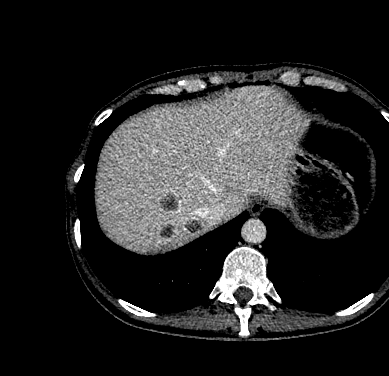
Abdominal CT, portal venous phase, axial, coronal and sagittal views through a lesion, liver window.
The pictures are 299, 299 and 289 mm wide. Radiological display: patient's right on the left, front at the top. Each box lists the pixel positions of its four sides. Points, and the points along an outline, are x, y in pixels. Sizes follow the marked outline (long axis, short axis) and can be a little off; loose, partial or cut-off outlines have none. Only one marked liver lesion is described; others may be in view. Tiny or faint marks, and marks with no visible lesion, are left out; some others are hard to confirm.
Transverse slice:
A poorly enhancing, hypoattenuating lesion is seen in the right hepatic lobe; it measures about 13 by 12 mm on this slice. Its attenuation is about 50 HU; the adjacent liver is about 110 HU. Location on the image: left=161, top=194, right=177, bottom=209.
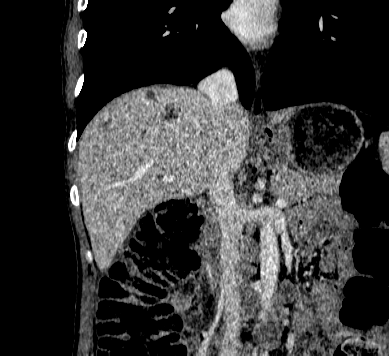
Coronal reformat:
15 by 12 mm. It lies within left=161, top=104, right=178, bottom=121.
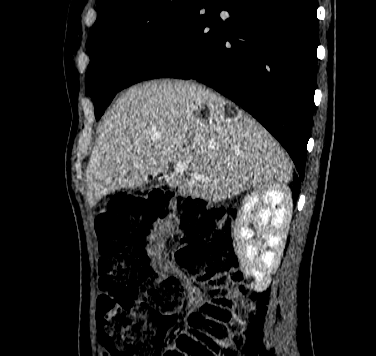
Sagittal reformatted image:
14 by 13 mm. Position: left=194, top=104, right=209, bottom=121.
Conclusion: The lesion is 1.4 x 1.2 x 1.5 cm in extent (transverse x anteroposterior x craniocaudal), about 1.1 mL.